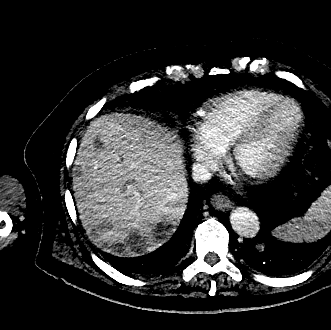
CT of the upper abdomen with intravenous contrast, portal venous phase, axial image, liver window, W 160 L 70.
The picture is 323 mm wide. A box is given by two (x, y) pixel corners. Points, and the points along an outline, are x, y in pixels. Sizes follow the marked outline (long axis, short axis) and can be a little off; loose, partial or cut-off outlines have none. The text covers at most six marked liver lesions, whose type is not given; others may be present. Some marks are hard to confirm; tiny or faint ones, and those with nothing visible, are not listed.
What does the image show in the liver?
This slice shows four marked areas, which belong to three liver lesions. (1a) Large poorly enhancing, hypoattenuating part in the right hepatic lobe, at (135, 243). (1b) Hypoattenuating part in the right liver lobe, posteriorly, at (96, 233). (2) Rounded hypoattenuating focal lesion, 11 x 10 mm, in the right liver lobe, within (93, 138)-(103, 148). (3) 7 mm hypoattenuating lesion in the right hepatic lobe, within (75, 168)-(80, 174). Lesion 3 is too small to characterize.
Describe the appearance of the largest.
Part 1a's attenuation is about 40 HU; the adjacent liver is about 85 HU. Its outline is notched, as when neighboring lesions touch.